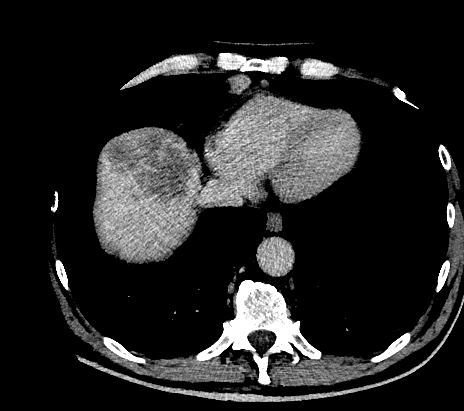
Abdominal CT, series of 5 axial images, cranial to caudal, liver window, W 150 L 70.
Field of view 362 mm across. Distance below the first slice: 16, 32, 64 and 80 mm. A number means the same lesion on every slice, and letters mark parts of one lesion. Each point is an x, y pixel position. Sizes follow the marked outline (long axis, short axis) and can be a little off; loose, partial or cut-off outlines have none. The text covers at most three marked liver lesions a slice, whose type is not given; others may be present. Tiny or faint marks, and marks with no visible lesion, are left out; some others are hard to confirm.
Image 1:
(1) There is a large hypoattenuating lesion mainly in the right lobe, subcapsular. It is larger on the slices below. It measures about 60 HU against about 85 HU in the liver around it. Position: (164, 168).
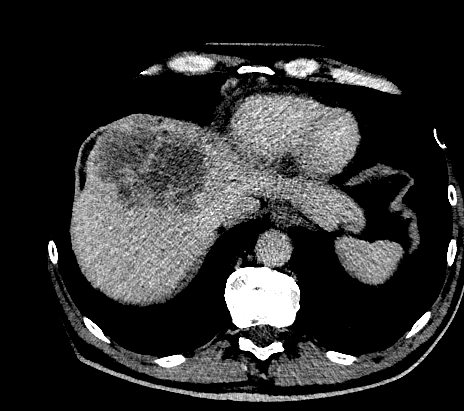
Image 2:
(1) There is a large hypoattenuating lesion mostly in the right hepatic lobe. Its attenuation is about 50 HU; the adjacent liver is about 80 HU. It lies at (166, 170).
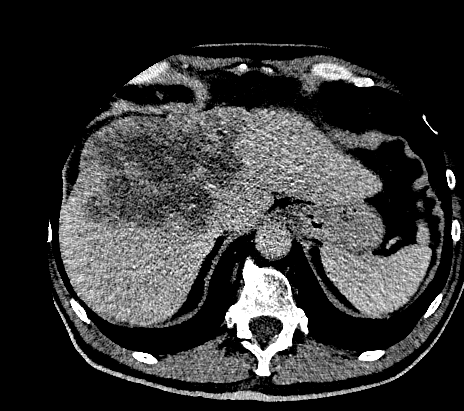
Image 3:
(1) Hypoattenuating lesion in the liver, about 146 by 105 mm. It measures about 45 HU against about 75 HU in the liver around it.
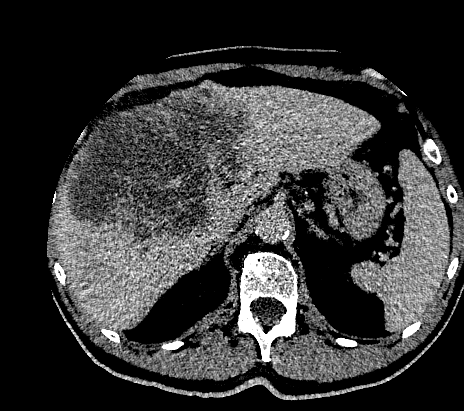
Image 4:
(1) Hypoattenuating mass lesion in the liver, about 158 by 108 mm. Its attenuation is about 40 HU; the adjacent liver is about 75 HU.
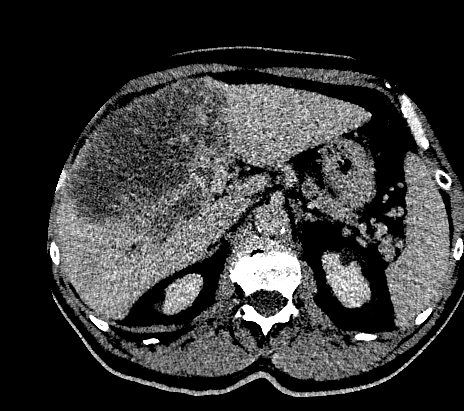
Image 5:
(1) There is a hypoattenuating lesion mainly in the right lobe, measuring about 149 by 103 mm. It measures about 40 HU against about 75 HU in the liver around it.
IMPRESSION: The scan holds one marked liver lesion in the right lobe.